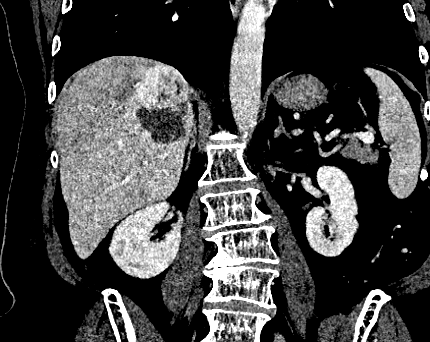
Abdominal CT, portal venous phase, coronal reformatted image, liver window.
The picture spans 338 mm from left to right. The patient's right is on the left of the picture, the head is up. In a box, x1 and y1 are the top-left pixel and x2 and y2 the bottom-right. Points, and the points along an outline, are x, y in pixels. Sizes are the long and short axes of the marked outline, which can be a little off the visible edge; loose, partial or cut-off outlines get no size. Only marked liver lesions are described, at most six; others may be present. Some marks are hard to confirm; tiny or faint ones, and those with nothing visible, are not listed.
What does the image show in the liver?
Two focal liver lesions are marked on this plane. (1) 62 by 44 mm mass with heterogeneous enhancement mostly in the right hepatic lobe, abutting the liver capsule, within x1=132 y1=67 x2=187 y2=143. (2) Hypoattenuating lesion in the right hepatic lobe, at (122, 93).
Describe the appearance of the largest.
Lesion 1 enhances only in part, measuring from about 20 to 155 HU.